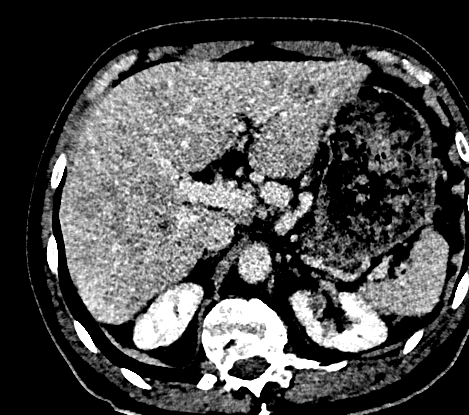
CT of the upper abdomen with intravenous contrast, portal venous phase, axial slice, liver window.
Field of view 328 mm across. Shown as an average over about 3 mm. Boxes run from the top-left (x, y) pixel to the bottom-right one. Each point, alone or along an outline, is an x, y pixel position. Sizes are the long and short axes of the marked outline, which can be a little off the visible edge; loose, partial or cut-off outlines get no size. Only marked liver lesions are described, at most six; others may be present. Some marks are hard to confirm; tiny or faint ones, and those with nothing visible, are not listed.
This slice shows at least six marked liver lesions. (1) Large mildly hypoattenuating mass lesion, mostly in the right hepatic lobe, at (137, 224). (2) Lobulated faintly hypoattenuating lesion in the liver, at (166, 108). (3) Hypoattenuating lesion in the left hepatic lobe, at (294, 162). (4) Rounded hypoattenuating lesion, 12 x 10 mm, in the left lobe, outline 277,73 281,73 284,76 284,82 280,86 273,87 271,85 270,79 274,74. (5) Hypoattenuating lesion in the left lobe, at (298, 88). (6) Hypoattenuating lesion, 7 mm, in the left liver lobe, outline 310,86 315,89 314,94 310,94 307,91. At this size, lesion 6 is too small to characterize. Lesion 1 is hypoattenuating to the liver parenchyma by about 15 HU (85 versus 100 HU). It may consist of adjoining lesions.